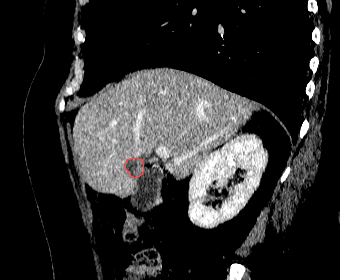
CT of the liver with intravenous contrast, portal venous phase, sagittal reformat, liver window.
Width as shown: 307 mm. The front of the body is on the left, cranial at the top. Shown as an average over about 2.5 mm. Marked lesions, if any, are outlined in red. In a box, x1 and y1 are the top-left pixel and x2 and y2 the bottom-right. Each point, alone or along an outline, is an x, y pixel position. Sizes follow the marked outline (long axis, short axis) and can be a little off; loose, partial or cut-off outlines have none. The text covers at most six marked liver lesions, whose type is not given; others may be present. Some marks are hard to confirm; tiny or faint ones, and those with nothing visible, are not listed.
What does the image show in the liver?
There is a hypoattenuating, poorly enhancing lesion in the liver, measuring about 17 x 16 mm.
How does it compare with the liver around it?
Its attenuation is about 40 HU; the adjacent liver is about 80 HU.